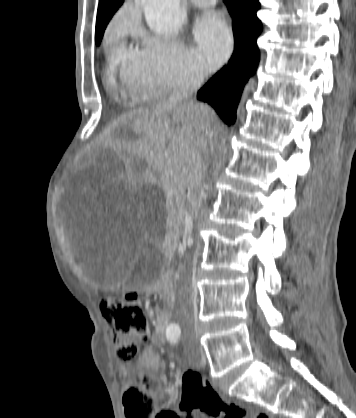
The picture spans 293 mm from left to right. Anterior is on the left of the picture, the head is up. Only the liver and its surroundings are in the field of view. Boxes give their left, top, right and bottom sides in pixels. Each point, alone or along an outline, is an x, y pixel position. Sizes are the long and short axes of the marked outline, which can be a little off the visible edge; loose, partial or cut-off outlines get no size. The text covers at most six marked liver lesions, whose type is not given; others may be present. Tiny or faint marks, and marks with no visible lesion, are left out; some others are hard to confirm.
Liver CT, portal venous phase, sagittal reconstruction, abdominal window (level 60, width 360 HU).
Findings: Two focal liver lesions are marked on this plane. (1) Large hypoattenuating, poorly enhancing lesion mostly in the left hepatic lobe, at (117, 226). (2) Hypoattenuating mass lesion in the left liver lobe, at (130, 129). Lesion 1's attenuation is about 35 HU; the adjacent liver is about 90 HU.
Conclusion: Two liver lesions in the left lobe on this plane.